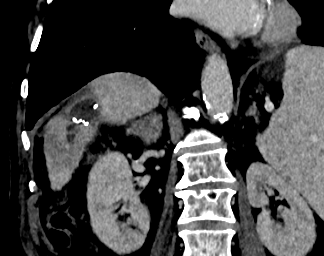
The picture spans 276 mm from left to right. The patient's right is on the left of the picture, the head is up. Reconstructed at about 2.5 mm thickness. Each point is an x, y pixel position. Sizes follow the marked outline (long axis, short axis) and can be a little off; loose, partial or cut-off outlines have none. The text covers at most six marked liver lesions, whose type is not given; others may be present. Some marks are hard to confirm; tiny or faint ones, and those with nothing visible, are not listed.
Portal venous abdominal CT, coronal reformat, narrow liver window (level 90, width 200 HU).
Findings: There is a slightly hypoattenuating lesion in the liver. Its attenuation is about 65 HU; the adjacent liver is about 80 HU. It is partially enhancing, ranging from about 25 to 75 HU. Its outline is notched, as when neighboring lesions touch. Position: (58, 149).
Summary: Slightly hypoattenuating lesion in the liver on this plane.